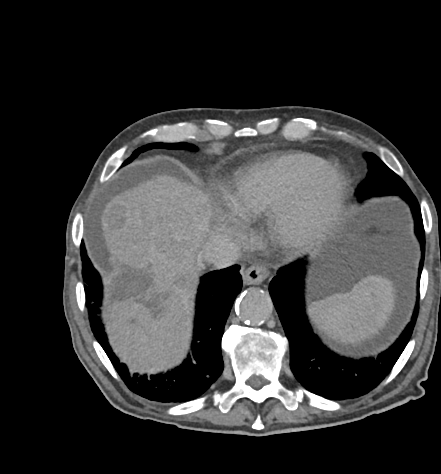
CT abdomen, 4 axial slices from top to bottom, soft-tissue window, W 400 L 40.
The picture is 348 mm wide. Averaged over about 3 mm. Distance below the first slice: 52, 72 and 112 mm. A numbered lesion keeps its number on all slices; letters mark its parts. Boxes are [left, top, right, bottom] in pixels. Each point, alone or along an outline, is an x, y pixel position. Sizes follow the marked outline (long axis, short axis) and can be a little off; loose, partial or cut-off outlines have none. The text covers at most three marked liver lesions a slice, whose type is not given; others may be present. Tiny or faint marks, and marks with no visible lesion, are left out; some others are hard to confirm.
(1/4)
This slice shows at least three marked liver lesions. (1) Large heterogeneous mass lesion in the right liver lobe, at (150, 325). (2) 22 by 16 mm mildly hypoattenuating focal lesion in the right hepatic lobe, within [106, 203, 125, 229]. (3) Hypoattenuating focal lesion, in the liver, at (215, 221). It is larger on the slices below.
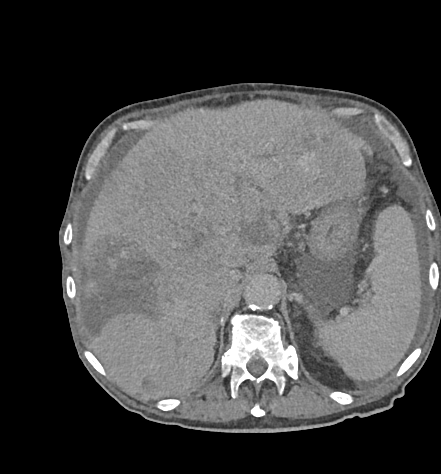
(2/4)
This slice shows at least four marked liver lesions. (1) Heterogeneous mass lesion, 136 by 84 mm, mainly in the right lobe, within [77, 235, 211, 393]. (3) Large heterogeneous lesion, in the liver, at (228, 200). (4) Hypoattenuating focal lesion in the liver, at (217, 314). Lesion 1's attenuation is heterogeneous, from about 20 to 80 HU.
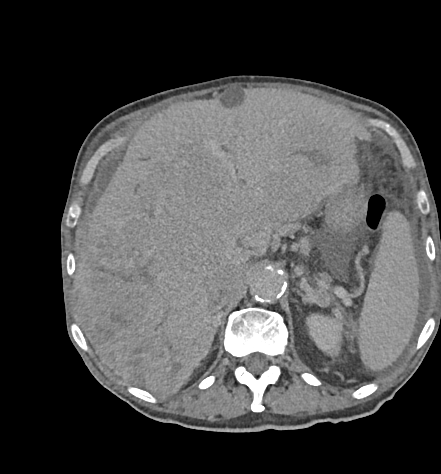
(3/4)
At least four marked liver lesions are seen on this slice. (1) Large heterogeneous lesion, in the right lobe, at (121, 310). (5) Hypoattenuating lesion in the left lobe, at (237, 99). (6) Hypoattenuating focal lesion in the left lobe, at (317, 158). Lesion 1's outline is notched, as when neighboring lesions touch.
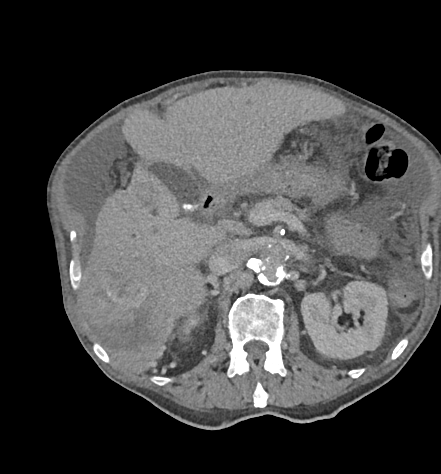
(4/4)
This slice shows three marked liver lesions. (1) Large slightly hypoattenuating mass lesion, in the right lobe, at (127, 282). It is larger on the slices above. (7) 23 by 19 mm mildly hypoattenuating focal lesion in the right hepatic lobe, within [135, 183, 159, 207]. (8) Hypoattenuating focal lesion, 3 mm, in the left lobe, within [247, 101, 249, 103]. Lesion 8 is too small to characterize. Lesion 1 is hypoattenuating to the liver parenchyma by about 10 HU (50 versus 60 HU). It may consist of adjoining lesions.
Conclusion: These slices show ten marked liver lesions in both lobes.